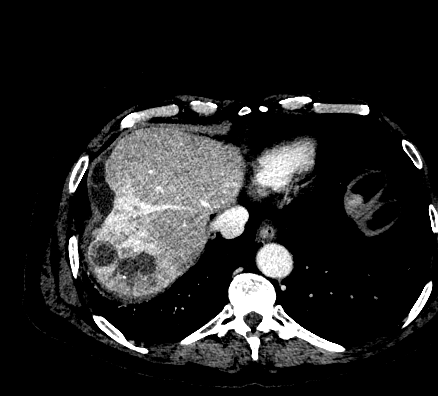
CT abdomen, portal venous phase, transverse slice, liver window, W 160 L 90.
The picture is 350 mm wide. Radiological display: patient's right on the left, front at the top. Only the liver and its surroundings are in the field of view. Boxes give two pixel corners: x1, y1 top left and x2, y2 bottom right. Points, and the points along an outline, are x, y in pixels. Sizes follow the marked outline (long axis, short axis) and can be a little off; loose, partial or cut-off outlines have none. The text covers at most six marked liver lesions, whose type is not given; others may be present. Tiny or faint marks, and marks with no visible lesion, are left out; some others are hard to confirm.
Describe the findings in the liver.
A hypoattenuating, poorly enhancing lesion is seen in the right liver lobe, posteriorly.
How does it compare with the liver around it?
It is hypoattenuating to the liver parenchyma by about 55 HU (55 versus 110 HU). Its outline is notched, as when neighboring lesions touch.
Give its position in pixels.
Position: (139, 270).